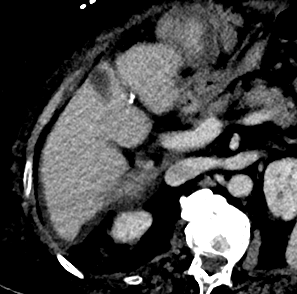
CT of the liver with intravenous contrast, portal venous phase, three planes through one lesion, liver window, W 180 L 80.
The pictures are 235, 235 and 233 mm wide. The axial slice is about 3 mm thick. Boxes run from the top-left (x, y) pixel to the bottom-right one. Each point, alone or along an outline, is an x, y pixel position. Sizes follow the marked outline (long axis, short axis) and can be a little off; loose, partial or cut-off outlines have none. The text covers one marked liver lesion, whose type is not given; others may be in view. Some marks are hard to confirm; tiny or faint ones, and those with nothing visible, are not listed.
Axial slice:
There is an oval poorly enhancing, hypoattenuating focal lesion in the right hepatic lobe, measuring about 27 by 17 mm. Its attenuation is about 45 HU; the adjacent liver is about 95 HU. Outline: 95,70 103,70 107,73 109,77 111,93 107,101 102,101 89,83 89,76.
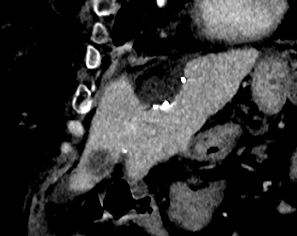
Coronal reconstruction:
24 by 22 mm. Its edge follows 99,148 107,149 111,154 114,163 111,170 105,173 104,175 95,176 87,171 85,163 87,161 88,155 92,150.
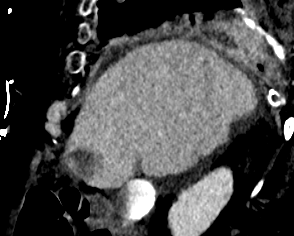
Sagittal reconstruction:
27 by 22 mm. Outline: 77,148 89,149 92,152 102,155 101,166 93,175 83,176 77,171 74,163 69,157 69,154 72,150.
Impression: The lesion spans 25 mm transverse, 28 mm anteroposterior and 23 mm craniocaudal, volume about 6.5 mL.